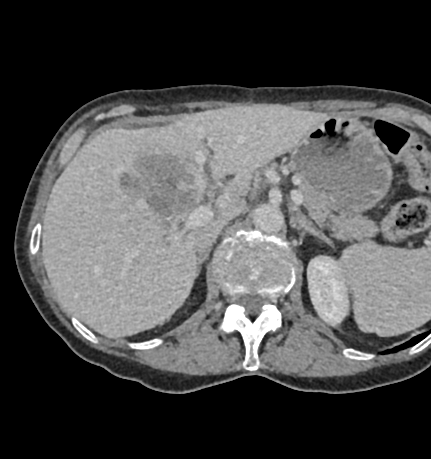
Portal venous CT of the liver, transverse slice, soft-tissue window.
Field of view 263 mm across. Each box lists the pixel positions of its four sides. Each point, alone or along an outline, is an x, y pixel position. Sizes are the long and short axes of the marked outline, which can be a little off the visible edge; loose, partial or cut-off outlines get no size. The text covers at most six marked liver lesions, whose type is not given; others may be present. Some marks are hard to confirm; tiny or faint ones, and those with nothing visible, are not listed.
An oval poorly enhancing, hypoattenuating lesion is seen mostly in the right hepatic lobe. It is larger on the slices below. It measures about 55 HU against about 100 HU in the liver around it. Location on the image: (167, 183).